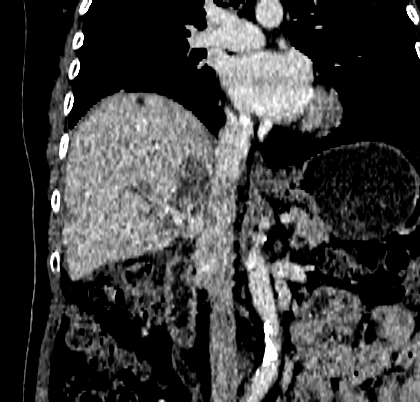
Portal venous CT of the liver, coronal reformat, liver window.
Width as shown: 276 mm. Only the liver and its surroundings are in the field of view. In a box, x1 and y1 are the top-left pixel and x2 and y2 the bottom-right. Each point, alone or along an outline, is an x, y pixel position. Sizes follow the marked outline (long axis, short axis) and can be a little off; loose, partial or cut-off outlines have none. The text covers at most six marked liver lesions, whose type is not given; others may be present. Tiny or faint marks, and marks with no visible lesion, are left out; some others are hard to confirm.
On this image: This plane shows two marked liver lesions. (1) Hypoattenuating lesion, in the liver, at (195, 185). (2) Hypoattenuating focal lesion, 7 mm, in the right lobe, outline 137,98 143,98 143,106 138,106 136,103. At this size, lesion 2 is too small to characterize. Lesion 1 is hypoattenuating to the liver parenchyma by about 45 HU (60 versus 105 HU). It enhances only in part, measuring from about 35 to 95 HU.
Impression: Two liver lesions on this plane.